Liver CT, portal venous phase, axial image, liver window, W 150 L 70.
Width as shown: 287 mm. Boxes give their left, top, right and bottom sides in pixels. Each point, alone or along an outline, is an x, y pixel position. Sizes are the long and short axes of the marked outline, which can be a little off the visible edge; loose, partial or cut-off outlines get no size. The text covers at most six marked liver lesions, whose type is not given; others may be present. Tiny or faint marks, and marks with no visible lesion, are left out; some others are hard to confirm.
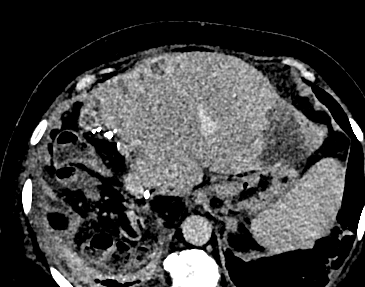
Four marked liver lesions are seen on this slice. (1) 53 by 43 mm hypoattenuating, poorly enhancing lesion in the liver, within left=260, top=102, right=314, bottom=166. (2) Hypoattenuating lesion in the liver, at (89, 117). (3) Hypoattenuating, poorly enhancing focal lesion in the liver, at (156, 67). This slice passes near its upper end. (4) Hypoattenuating lesion, in the liver, at (124, 88). This slice passes near its upper end. Lesion 1 is hypoattenuating to the liver parenchyma by about 35 HU (45 versus 80 HU).